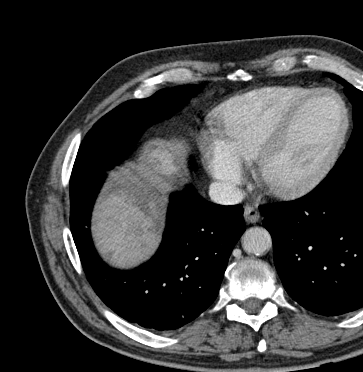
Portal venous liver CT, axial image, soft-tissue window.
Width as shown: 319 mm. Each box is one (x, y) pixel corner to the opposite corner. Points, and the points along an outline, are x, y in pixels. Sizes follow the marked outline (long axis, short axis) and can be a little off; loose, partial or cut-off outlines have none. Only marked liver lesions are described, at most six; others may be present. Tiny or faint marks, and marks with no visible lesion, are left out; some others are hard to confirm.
Findings: A hypoattenuating, poorly enhancing mass is seen in the right hepatic lobe. This slice passes near its upper end. It measures about 35 HU against about 80 HU in the liver around it. It lies at (145, 186).
Conclusion: Hypoattenuating, poorly enhancing mass in the right hepatic lobe.